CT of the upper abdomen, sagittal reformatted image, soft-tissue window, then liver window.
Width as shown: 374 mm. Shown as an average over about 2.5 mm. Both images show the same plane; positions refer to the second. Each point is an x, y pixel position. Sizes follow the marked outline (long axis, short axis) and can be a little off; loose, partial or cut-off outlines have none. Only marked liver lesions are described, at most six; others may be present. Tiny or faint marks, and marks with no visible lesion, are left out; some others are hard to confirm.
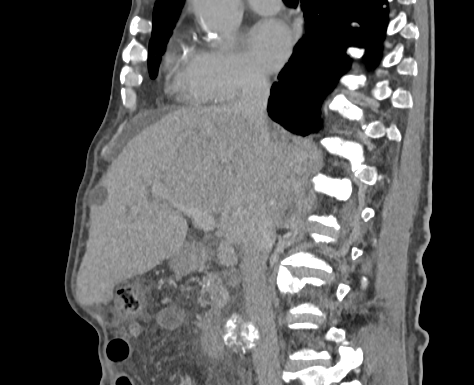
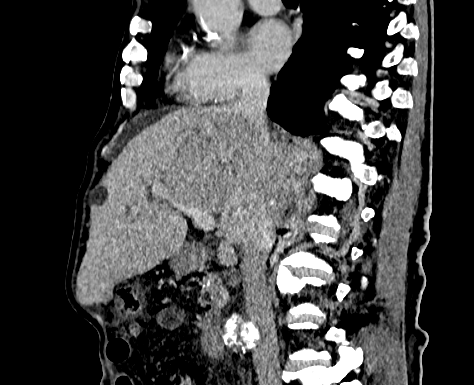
Findings: This plane shows at least three marked liver lesions. (1) Large lesion, mainly in the left lobe, at (200, 159). (2) Hypoattenuating focal lesion in the liver, at (286, 211). (3) 18 by 11 mm hypoattenuating lesion in the left hepatic lobe, at (101, 194).
IMPRESSION: Multiple liver lesions.